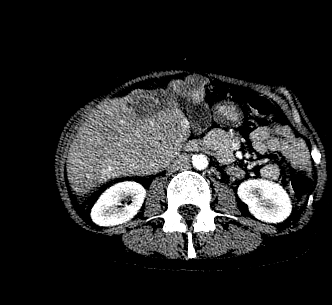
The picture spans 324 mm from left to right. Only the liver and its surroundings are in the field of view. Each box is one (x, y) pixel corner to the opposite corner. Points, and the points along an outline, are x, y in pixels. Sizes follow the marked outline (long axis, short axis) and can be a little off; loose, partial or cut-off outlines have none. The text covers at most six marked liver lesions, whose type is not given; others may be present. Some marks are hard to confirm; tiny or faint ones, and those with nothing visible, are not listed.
Abdominal CT, axial slice, liver window, W 160 L 80.
{"findings": "Oval hypoattenuating mass in the liver, subcapsular, about 45 by 28 mm.", "appearance": "It measures about 55 HU against about 80 HU in the liver around it.", "position": "(127, 89) to (172, 118).", "impression": "Oval hypoattenuating mass, 4.5 cm, in the liver."}